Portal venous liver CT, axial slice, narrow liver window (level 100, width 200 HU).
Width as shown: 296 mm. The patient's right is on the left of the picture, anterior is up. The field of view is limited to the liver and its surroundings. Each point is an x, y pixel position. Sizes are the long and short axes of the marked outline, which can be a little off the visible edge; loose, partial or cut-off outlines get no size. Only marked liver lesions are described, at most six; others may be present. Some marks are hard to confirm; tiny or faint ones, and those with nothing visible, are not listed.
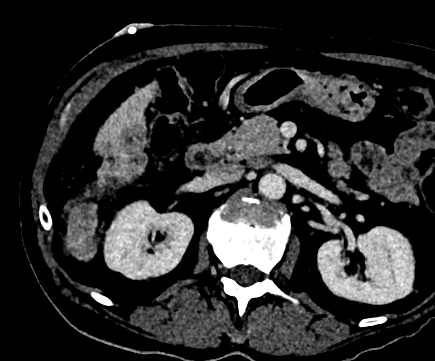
{"findings": "One marked liver lesion appears as at least two separate parts on this slice. (1a) Lobulated part, in the right liver lobe, subcapsular, at (123, 162). This slice passes near its lower end. (1b) Part in the right liver lobe, subcapsular, at (83, 220). It is larger on the slices above.", "appearance": "Part 1a enhances unevenly, from about 45 to 110 HU. Its outline is notched, as when neighboring lesions touch."}